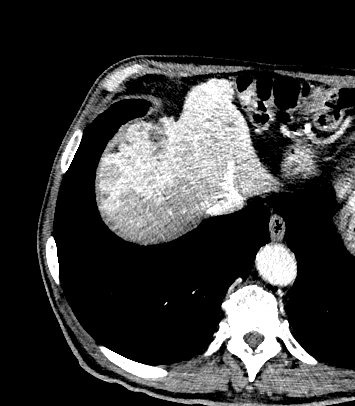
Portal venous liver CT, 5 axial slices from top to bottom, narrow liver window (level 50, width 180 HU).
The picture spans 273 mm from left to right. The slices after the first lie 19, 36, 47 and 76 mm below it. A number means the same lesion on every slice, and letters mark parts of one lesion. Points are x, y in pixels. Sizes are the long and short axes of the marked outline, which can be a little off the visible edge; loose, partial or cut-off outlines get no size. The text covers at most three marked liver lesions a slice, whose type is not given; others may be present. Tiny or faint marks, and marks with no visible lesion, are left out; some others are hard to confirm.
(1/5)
Three marked liver lesions are seen on this slice. (1) Hypoattenuating lesion, in the liver, at (157, 138). This slice passes near its upper end. (2) Rounded lesion, 1.5 x 1.4 cm, in the right liver lobe, at (111, 173). (3) Hypoattenuating lesion, 0.5 cm, in the right liver lobe, at (105, 195). Lesion 3 is too small to characterize.
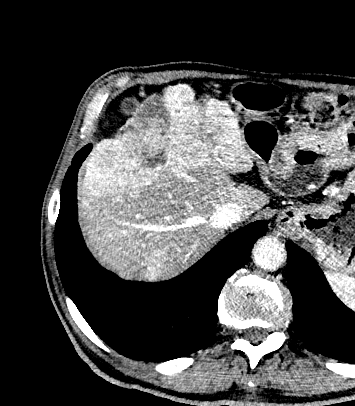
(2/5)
Two marked liver lesions are seen on this slice. (1) Hypoattenuating lesion, 5.5 x 3.0 cm, in the liver, at (149, 127). (4) Hyperattenuating lesion in the right lobe, subcapsular, at (150, 274). Lesion 1 is hypoattenuating to the liver parenchyma by about 30 HU (70 versus 100 HU). It enhances only in part, measuring from about 35 to 100 HU.
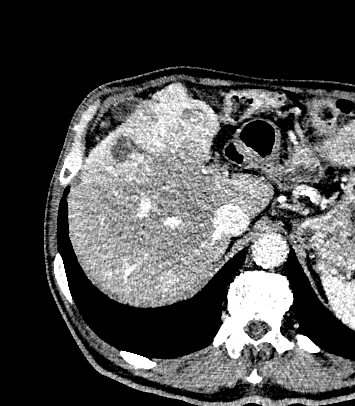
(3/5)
At least two marked liver lesions are seen on this slice. (5) Hypoattenuating focal lesion, 1.9 x 1.6 cm, in the right hepatic lobe, at (120, 149). (6) Hypoattenuating focal lesion in the left liver lobe, at (196, 113). Lesion 5 is hypoattenuating to the liver parenchyma by about 60 HU (35 versus 95 HU). It is well circumscribed.
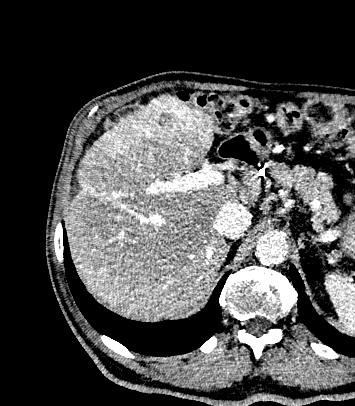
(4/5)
(7) Hypoattenuating lesion in the liver, about 1.2 x 1.2 cm. It is hypoattenuating to the liver parenchyma by about 30 HU (70 versus 100 HU). Location on the image: (166, 119).
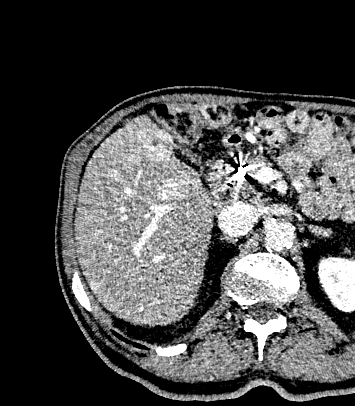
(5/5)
(8) There is a hyperattenuating lesion in the liver. Its attenuation is about 100 HU; the adjacent liver is about 75 HU. Location on the image: (160, 145).
Impression: These slices show eight marked liver lesions in both lobes. The largest is 3.2 x 5.5 x 4.2 cm in extent (transverse x anteroposterior x craniocaudal), about 31 mL.